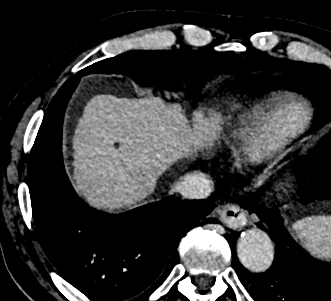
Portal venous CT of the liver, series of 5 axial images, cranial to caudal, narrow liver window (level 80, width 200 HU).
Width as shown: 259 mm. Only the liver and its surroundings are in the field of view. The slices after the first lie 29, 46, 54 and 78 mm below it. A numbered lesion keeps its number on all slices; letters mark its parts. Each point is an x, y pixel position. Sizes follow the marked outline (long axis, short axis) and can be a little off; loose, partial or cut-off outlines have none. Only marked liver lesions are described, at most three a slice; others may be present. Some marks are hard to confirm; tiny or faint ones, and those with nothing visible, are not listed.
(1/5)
(1) This slice shows a hypoattenuating lesion in the liver, about 6 mm. At this size it is too small to characterize. It lies at (116, 145).
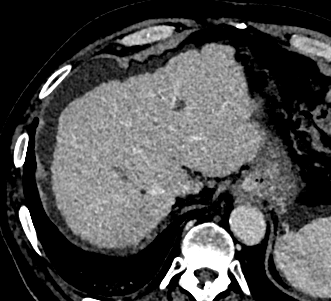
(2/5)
(2) This slice shows a hypoattenuating lesion in the right lobe, about 5 mm. It is too small to characterize. Location on the image: (142, 191).
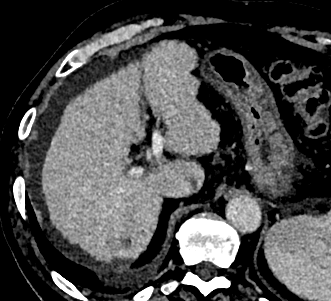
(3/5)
(3) This slice shows a rounded hypoattenuating, poorly enhancing focal lesion in the right hepatic lobe, toward the back. This slice passes near its upper end. It is hypoattenuating to the liver parenchyma by about 40 HU (55 versus 95 HU). It lies at (124, 242).
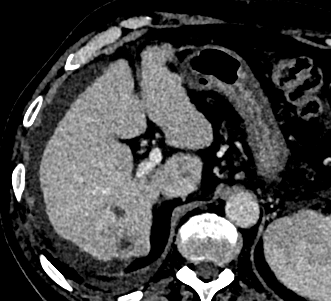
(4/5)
Two marked liver lesions are seen on this slice. (3) Hypoattenuating, poorly enhancing lesion in the right liver lobe, posteriorly, at (121, 243). (4) 10 x 7 mm hypoattenuating lesion in the right hepatic lobe, toward the back, at (118, 212). Lesion 3 is hypoattenuating to the liver parenchyma by about 40 HU (50 versus 90 HU).
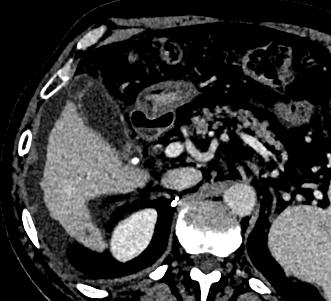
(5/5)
(5) There is a hypoattenuating lesion in the right hepatic lobe, posteriorly, measuring about 7 mm. At this size it is too small to characterize. Position: (87, 233).
Impression: Five marked liver lesions are seen on these slices.